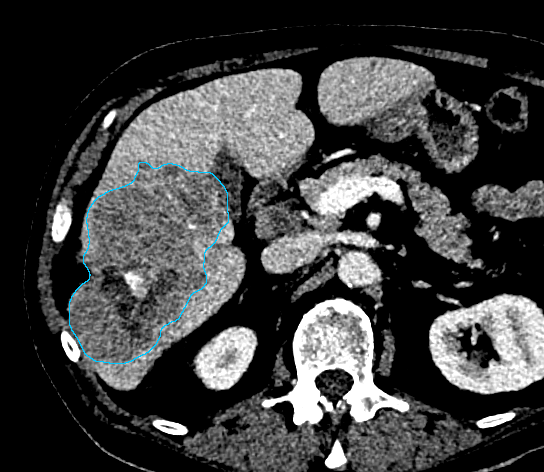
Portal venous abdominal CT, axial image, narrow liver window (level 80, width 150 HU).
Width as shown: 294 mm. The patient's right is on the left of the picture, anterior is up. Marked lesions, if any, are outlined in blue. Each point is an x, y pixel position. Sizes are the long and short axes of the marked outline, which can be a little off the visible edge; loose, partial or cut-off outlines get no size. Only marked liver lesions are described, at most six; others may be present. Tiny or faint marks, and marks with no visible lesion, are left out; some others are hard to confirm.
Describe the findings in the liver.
A hypoattenuating lesion is seen in the right liver lobe; it measures about 119 by 74 mm on this slice.
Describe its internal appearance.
It is hypoattenuating to the liver parenchyma by about 25 HU (70 versus 95 HU). It enhances only in part, measuring from about 35 to 95 HU.